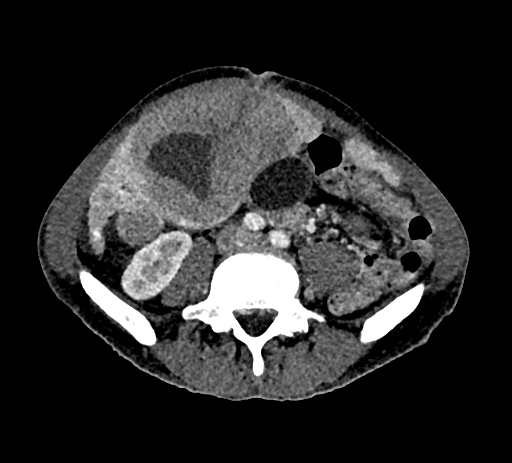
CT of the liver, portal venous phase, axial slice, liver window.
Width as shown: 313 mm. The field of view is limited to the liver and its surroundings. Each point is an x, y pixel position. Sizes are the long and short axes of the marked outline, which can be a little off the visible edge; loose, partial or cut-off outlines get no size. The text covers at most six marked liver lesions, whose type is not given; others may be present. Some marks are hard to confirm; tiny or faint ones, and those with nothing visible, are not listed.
Findings: At least two marked liver lesions are seen on this slice. (1) Large hypoattenuating lesion in the liver, at (202, 153). (2) Hypoattenuating lesion in the right lobe, at (138, 224). This slice passes near its lower end. Lesion 1's attenuation is about 75 HU; the adjacent liver is about 100 HU. It is partially enhancing, ranging from about 25 to 95 HU.
Conclusion: Multiple liver lesions in both lobes.